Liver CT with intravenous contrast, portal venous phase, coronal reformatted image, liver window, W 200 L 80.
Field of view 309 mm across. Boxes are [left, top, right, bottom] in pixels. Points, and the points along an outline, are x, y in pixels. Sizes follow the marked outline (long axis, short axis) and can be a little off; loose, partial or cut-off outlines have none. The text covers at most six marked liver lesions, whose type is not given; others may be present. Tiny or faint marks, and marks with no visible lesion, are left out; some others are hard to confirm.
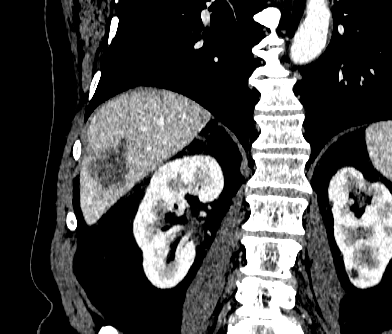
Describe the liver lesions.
There is a hypoattenuating, poorly enhancing lesion in the right liver lobe, measuring about 42 x 33 mm.
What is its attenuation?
It is hypoattenuating to the liver parenchyma by about 60 HU (50 versus 110 HU).
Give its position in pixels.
Outline: 121,139 125,139 127,142 127,159 129,170 126,175 126,182 122,187 104,188 91,176 88,170 88,165 98,151 100,151 101,149 108,148 109,146 115,145.